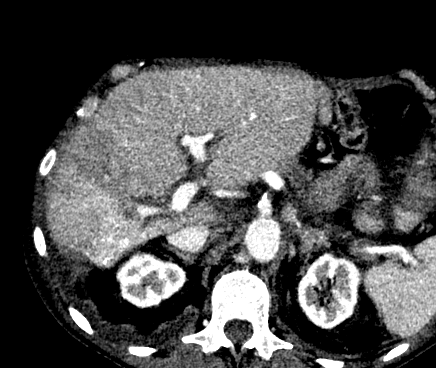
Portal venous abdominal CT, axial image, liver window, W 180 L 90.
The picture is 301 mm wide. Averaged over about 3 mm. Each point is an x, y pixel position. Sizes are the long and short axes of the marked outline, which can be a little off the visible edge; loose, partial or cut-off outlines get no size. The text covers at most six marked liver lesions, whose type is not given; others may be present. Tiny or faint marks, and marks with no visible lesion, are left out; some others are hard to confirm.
- Findings: Hypoattenuating mass in the right lobe.
- Appearance: Its attenuation is about 85 HU; the adjacent liver is about 105 HU.
- Position: (94, 158).
- Impression: Hypoattenuating mass in the right lobe on this slice.